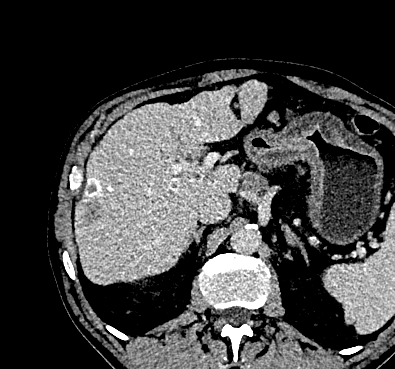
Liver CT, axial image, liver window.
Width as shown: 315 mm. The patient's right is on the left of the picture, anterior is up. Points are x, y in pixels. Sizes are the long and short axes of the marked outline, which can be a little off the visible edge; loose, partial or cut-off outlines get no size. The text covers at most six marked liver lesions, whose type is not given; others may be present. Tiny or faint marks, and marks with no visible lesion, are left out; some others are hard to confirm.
{"findings": "Two focal liver lesions are marked on this slice. (1) Hypoattenuating lesion, 18 by 16 mm, in the right hepatic lobe, at (91, 212). (2) Hypoattenuating lesion in the right lobe, at (92, 188).", "appearance": "Lesion 1 is hypoattenuating to the liver parenchyma by about 25 HU (55 versus 80 HU).", "impression": "Two liver lesions in the right lobe, the largest 1.8 cm on this slice."}